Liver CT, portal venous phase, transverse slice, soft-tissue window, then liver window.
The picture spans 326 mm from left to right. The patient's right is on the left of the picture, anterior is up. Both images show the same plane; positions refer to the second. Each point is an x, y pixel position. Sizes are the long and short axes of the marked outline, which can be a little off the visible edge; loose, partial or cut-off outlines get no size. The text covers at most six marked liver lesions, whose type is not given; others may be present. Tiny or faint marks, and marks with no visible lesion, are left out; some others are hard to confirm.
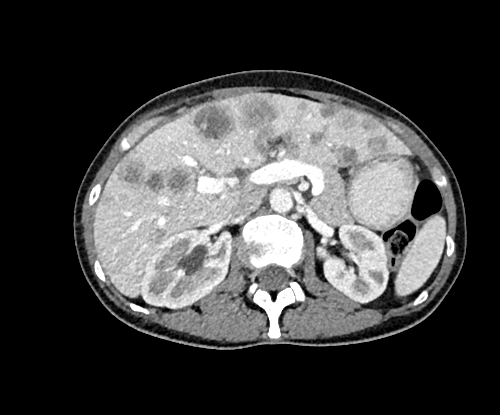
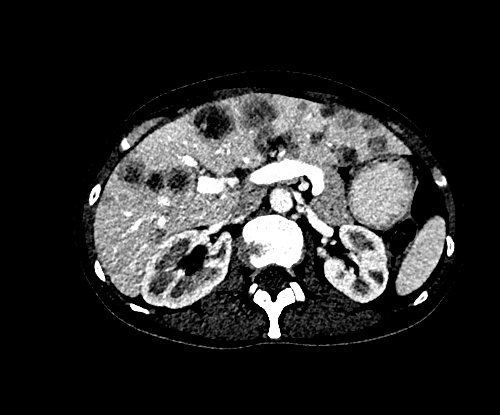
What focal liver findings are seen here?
This slice shows five marked areas, which belong to four liver lesions. (1) Large hypoattenuating lesion in the liver, at (269, 118). (2) Lobulated hypoattenuating lesion, in the right lobe, at (177, 180). It is larger on the slices below. (3a) Hypoattenuating part, 5.0 x 1.5 cm overall, mainly in the left lobe, at (375, 145). (3b) Hypoattenuating part, 1.8 x 1.4 cm, in the liver, at (348, 155). (4) 1.1 x 0.8 cm hypoattenuating focal lesion in the left lobe, at (317, 137).
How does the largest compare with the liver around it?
Lesion 1's attenuation is about 95 HU; the adjacent liver is about 150 HU. It is partially enhancing, ranging from about 35 to 160 HU. It may consist of adjoining lesions.